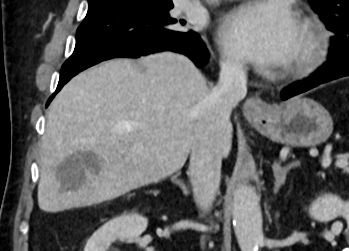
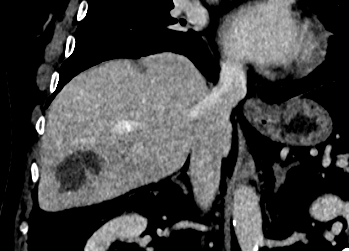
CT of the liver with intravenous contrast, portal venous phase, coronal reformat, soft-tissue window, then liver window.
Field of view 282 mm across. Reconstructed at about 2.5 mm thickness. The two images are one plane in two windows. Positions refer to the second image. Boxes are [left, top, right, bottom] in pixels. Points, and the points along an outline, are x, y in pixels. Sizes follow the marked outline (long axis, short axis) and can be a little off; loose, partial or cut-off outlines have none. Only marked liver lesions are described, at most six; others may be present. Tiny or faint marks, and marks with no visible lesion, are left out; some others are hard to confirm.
This plane shows a hypoattenuating mass lesion in the right liver lobe. Its attenuation is about 40 HU; the adjacent liver is about 95 HU. It is partially enhancing, ranging from about 25 to 85 HU. Position: (83, 171).